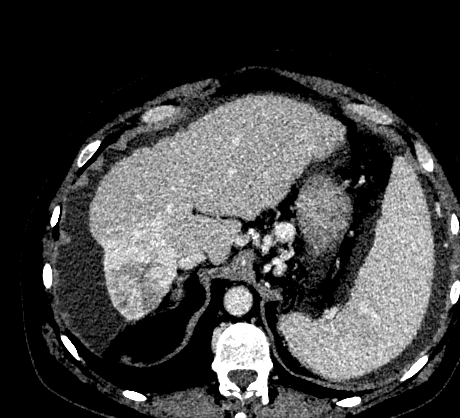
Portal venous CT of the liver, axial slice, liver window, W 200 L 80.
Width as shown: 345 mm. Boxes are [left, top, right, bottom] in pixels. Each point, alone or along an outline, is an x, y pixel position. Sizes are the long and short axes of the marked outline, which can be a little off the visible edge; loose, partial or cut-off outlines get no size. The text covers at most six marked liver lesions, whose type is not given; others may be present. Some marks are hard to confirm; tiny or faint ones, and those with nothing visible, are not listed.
Description: There is a round hypoattenuating lesion in the right hepatic lobe, posteriorly, measuring about 47 by 43 mm. Its attenuation is about 100 HU; the adjacent liver is about 130 HU. Its outline runs through 151,260 160,265 159,282 163,289 163,292 155,306 148,312 136,317 126,316 121,309 113,302 108,291 109,271 126,263 148,262.
IMPRESSION: Round hypoattenuating lesion in the right hepatic lobe, up to 4.7 cm here.